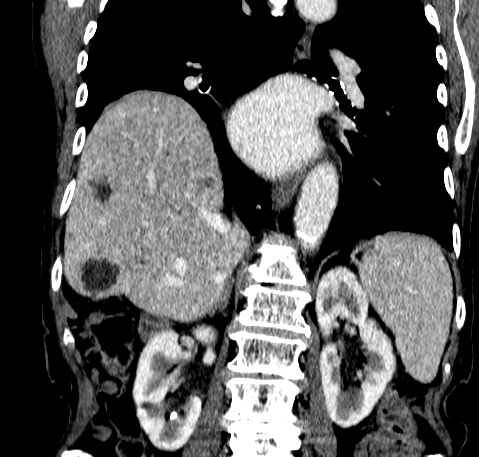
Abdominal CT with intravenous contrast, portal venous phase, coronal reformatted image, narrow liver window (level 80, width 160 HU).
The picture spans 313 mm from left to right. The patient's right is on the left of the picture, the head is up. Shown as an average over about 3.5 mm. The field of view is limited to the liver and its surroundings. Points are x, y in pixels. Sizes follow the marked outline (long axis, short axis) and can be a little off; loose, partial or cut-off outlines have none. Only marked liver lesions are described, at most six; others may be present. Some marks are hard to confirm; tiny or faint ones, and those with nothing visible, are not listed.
- Findings: This plane shows three marked liver lesions. (1) Round hypoattenuating lesion, 27 by 24 mm, in the right liver lobe, at (97, 275). (2) 18 by 15 mm poorly enhancing, hypoattenuating lesion in the right liver lobe, at (103, 190). (3) Hypoattenuating lesion in the right lobe, at (208, 183). This plane passes near its edge.
- Appearance: Lesion 1's attenuation is about 30 HU; the adjacent liver is about 100 HU. It is well circumscribed.
- Impression: Multiple liver lesions in the right lobe, up to 2.7 cm here. All are hypoattenuating to the liver.